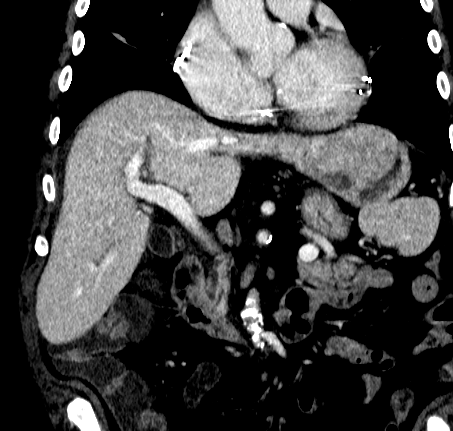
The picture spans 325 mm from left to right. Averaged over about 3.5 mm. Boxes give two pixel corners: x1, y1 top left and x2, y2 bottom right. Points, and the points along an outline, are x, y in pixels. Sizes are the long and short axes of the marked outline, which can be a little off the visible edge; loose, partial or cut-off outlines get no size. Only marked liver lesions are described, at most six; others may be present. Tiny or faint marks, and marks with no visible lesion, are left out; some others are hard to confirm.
CT of the liver, portal venous phase, coronal reformatted image, liver window, W 180 L 100.
This plane shows a large heterogeneously enhancing lesion in the left liver lobe. It ranges from about 50 to 120 HU. Position: (367, 169).